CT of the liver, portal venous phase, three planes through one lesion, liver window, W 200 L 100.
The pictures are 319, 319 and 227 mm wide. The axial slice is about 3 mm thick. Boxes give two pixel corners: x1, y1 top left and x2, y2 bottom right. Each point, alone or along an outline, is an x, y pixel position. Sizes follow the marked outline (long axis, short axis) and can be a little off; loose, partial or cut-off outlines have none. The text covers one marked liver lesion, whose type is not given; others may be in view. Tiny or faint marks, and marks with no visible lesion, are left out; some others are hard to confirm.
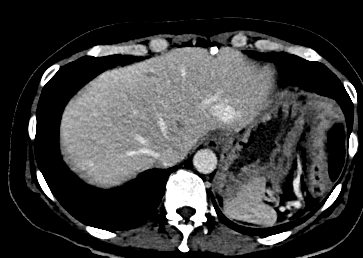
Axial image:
There is a hyperattenuating lesion in the left liver lobe, measuring about 2.0 x 1.6 cm. It measures about 155 HU against about 115 HU in the liver around it. Its outline runs through 217,105 228,105 232,107 235,112 234,118 229,122 224,122 218,119 215,113 215,107.
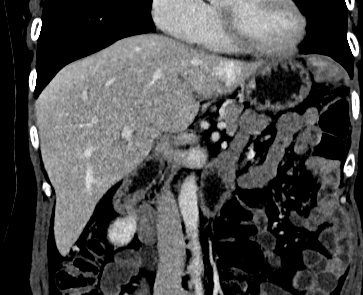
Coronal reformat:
2.0 x 1.6 cm. Its edge follows 220,61 228,61 234,67 233,79 227,79 224,76 217,73 216,66 220,64.
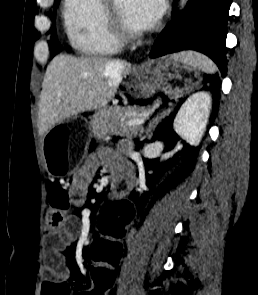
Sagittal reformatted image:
1.7 x 1.5 cm. Its edge follows 114,61 119,61 122,66 121,77 119,77 118,80 111,78 106,73 106,68.
Summary: Hyperattenuating lesion in the left liver lobe.